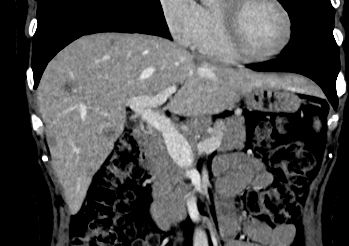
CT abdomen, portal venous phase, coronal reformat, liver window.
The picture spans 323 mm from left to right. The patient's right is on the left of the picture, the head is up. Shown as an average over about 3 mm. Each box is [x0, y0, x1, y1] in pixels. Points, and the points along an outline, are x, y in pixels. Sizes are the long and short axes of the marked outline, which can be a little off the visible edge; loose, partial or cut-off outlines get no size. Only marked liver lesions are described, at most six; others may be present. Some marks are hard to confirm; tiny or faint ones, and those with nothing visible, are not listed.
Description: This plane shows at least three marked liver lesions. (1) 11 x 8 mm hypoattenuating lesion in the right liver lobe, within [103, 129, 114, 137]. (2) 10 x 10 mm hypoattenuating lesion in the right lobe, within [63, 83, 73, 92]. (3) 7 mm hypoattenuating lesion in the left liver lobe, within [193, 58, 199, 64]. Lesion 3 is too small to characterize. Lesion 1's attenuation is about 80 HU; the adjacent liver is about 110 HU.
Impression: Multiple liver lesions in both lobes, up to 1.1 cm here. All are hypoattenuating to the liver.